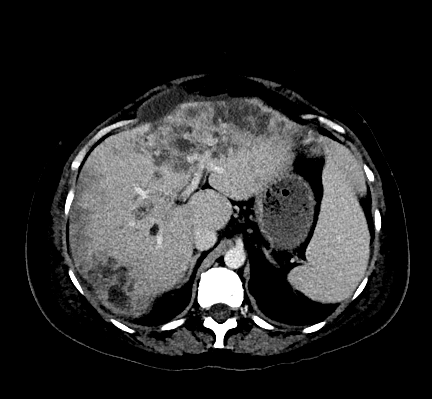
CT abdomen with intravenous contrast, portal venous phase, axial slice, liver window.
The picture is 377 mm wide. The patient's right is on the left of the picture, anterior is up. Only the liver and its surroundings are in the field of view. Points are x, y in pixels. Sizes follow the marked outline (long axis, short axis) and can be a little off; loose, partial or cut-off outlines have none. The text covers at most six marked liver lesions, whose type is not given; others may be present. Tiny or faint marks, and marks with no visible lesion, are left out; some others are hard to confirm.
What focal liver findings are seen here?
There are at least six marked areas on this slice; they are parts of at least three liver lesions. (1a) Large hypoattenuating part mostly in the left hepatic lobe, at (168, 138). (1b) 59 by 37 mm ovoid poorly enhancing, hypoattenuating part in the right lobe, toward the back, at (103, 277). (1c) Lobulated poorly enhancing, hypoattenuating part in the left hepatic lobe, 26 by 18 mm overall, at (222, 148). (1d) 19 by 13 mm hypoattenuating part in the right lobe, at (143, 210). (2) Hypoattenuating lesion, 10 by 8 mm, in the right liver lobe, at (154, 230). (3) Hypoattenuating focal lesion, 7 mm, in the liver, at (157, 175). Lesion 3 is too small to characterize.
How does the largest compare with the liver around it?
Part 1a is hypoattenuating to the liver parenchyma by about 25 HU (55 versus 80 HU). Its outline is notched, as when neighboring lesions touch.